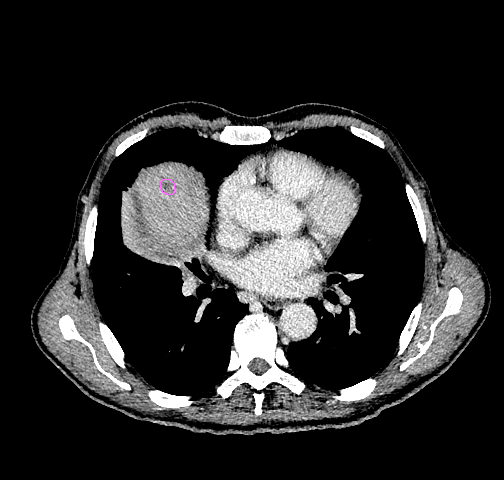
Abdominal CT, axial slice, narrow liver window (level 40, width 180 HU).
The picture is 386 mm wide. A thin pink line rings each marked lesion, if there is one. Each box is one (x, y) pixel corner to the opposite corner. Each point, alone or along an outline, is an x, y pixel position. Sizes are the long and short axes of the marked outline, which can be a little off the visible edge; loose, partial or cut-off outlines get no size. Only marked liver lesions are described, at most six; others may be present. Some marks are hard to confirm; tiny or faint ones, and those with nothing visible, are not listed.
Findings: Hypoattenuating lesion in the liver, about 1.2 x 1.0 cm. It is hypoattenuating to the liver parenchyma by about 25 HU (45 versus 70 HU).
Summary: Hypoattenuating lesion, 1.2 cm, in the liver.